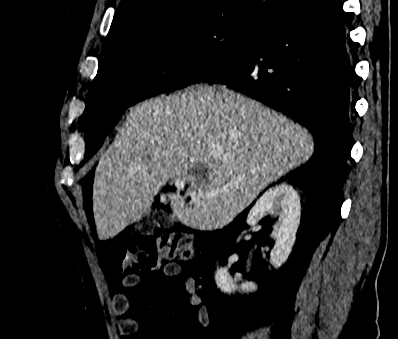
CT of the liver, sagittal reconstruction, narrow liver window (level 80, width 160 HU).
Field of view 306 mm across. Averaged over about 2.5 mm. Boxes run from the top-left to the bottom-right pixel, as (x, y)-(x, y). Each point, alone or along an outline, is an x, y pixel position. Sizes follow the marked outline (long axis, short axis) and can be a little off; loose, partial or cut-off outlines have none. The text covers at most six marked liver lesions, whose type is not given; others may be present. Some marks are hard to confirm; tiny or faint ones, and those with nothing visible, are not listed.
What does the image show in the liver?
Two focal liver lesions are marked on this plane. (1) Rounded hypoattenuating focal lesion, 20 by 18 mm, in the right lobe, outline (197, 162) (205, 162) (210, 169) (209, 181) (204, 186) (196, 186) (190, 182) (190, 177) (188, 173) (189, 169). (2) Hypoattenuating focal lesion, in the right lobe, subcapsular, at (218, 89).
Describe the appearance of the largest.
Lesion 1 is hypoattenuating to the liver parenchyma by about 35 HU (55 versus 90 HU).